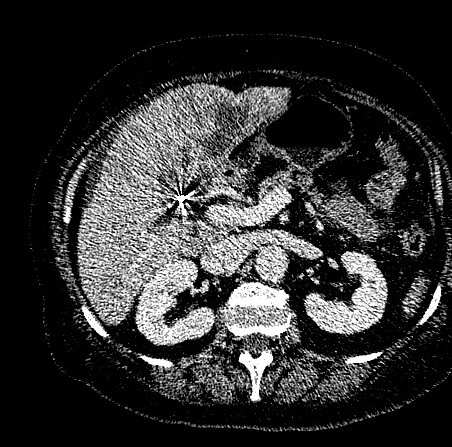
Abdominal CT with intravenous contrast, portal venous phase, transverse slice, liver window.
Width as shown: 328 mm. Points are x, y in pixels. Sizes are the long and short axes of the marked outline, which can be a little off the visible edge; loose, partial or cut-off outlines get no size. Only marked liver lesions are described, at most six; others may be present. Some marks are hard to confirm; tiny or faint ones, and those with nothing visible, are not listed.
- Findings: There are at least five marked areas on this slice; they are parts of at least four liver lesions. (1a) Large poorly enhancing, hypoattenuating part, mostly in the left hepatic lobe, subcapsular, at (224, 124). (1b) Mildly hypoattenuating part in the right lobe, at (117, 167). (2) Hypoattenuating lesion in the liver, at (169, 180). (3) Hypoattenuating focal lesion, in the liver, at (194, 233). (4) Hypoattenuating lesion in the liver, at (186, 159).
- Appearance: Part 1a's attenuation is about 45 HU; the adjacent liver is about 80 HU.
- Impression: Multiple liver lesions in both lobes. All are hypoattenuating to the liver.